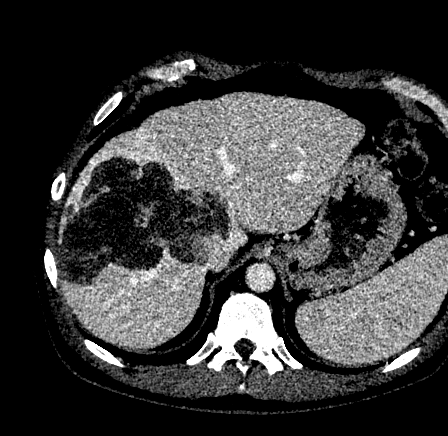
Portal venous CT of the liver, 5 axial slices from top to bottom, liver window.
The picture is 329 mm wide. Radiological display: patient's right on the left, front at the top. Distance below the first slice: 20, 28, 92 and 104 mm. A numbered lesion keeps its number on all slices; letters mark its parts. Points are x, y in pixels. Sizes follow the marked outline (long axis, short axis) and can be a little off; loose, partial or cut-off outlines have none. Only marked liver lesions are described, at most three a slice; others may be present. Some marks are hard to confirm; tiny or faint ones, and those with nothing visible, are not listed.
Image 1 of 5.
(1) This slice shows a lobulated hypoattenuating mass mainly in the right lobe, about 13.2 x 8.6 cm overall. Its attenuation is about 40 HU; the adjacent liver is about 120 HU. It enhances only in part.
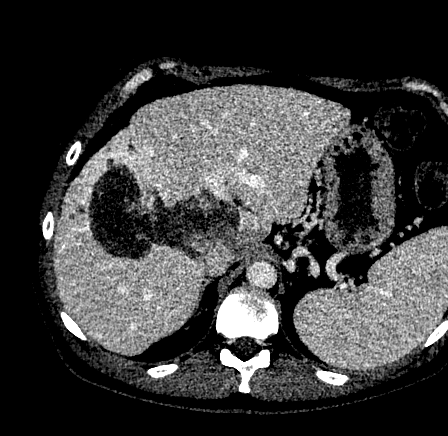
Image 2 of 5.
This slice shows two marked areas that join into one lesion outside it. (1a) Hypoattenuating part in the liver, 12.0 x 5.8 cm overall, at (124, 223). (1b) Hypoattenuating part, 0.5 cm, in the right lobe, at (81, 210). Part 1a's attenuation is about 45 HU; the adjacent liver is about 115 HU. It enhances only in part.
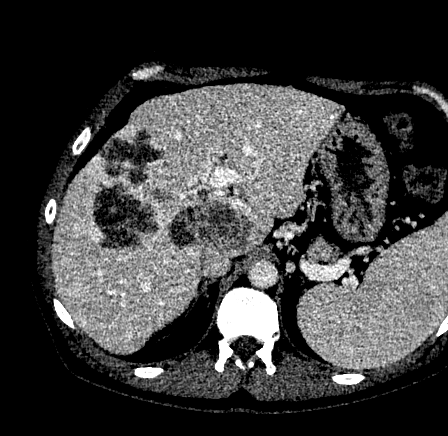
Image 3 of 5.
One marked liver lesion appears as two separate parts on this slice. (1a) Large hypoattenuating part, mostly in the right hepatic lobe, at (119, 216). (1b) 6.1 x 4.1 cm hypoattenuating part in the liver, at (208, 223). Part 1a measures about 50 HU against about 115 HU in the liver around it. It is partially enhancing, ranging from about 25 to 90 HU.
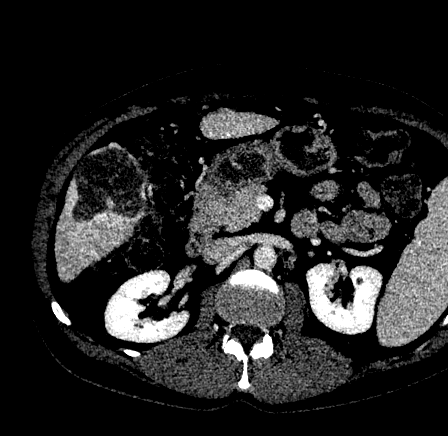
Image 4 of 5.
(1) There is a large poorly enhancing, hypoattenuating lesion in the right hepatic lobe. It is larger on the slices above. Its attenuation is about 35 HU; the adjacent liver is about 115 HU. Location on the image: (107, 179).
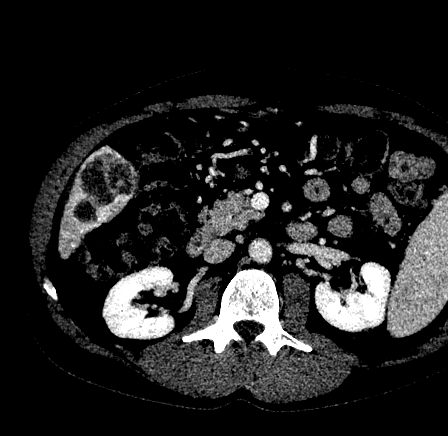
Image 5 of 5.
(1) There is a lobulated hypoattenuating lesion in the right lobe. It is larger on the slices above. It is hypoattenuating to the liver parenchyma by about 65 HU (45 versus 110 HU). It enhances only in part, measuring from about 25 to 85 HU. Location on the image: (105, 177).
Summary: Marked liver lesions in the right lobe, with areas that join one another between slices.